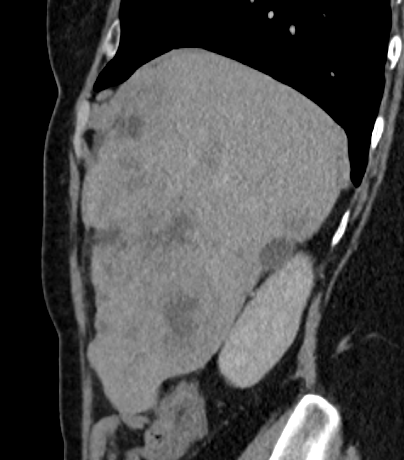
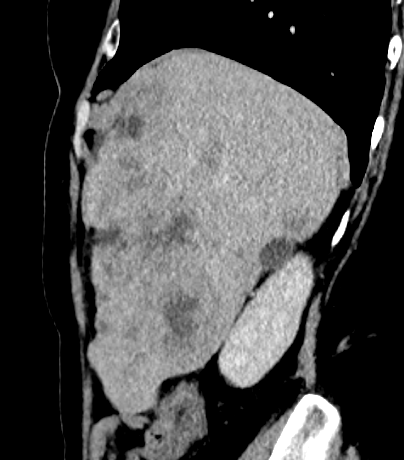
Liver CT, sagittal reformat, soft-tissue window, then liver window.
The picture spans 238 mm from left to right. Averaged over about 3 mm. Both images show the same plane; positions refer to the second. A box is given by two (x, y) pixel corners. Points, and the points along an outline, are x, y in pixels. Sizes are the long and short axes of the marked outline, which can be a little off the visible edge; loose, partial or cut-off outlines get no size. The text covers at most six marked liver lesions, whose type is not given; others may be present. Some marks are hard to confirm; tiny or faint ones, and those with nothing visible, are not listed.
Description: There are at least five marked areas on this plane; they are parts of at least four liver lesions. (1a) Large faintly hypoattenuating part, in the right lobe, at (162, 239). (1b) Mildly hypoattenuating part mostly in the right hepatic lobe, at (138, 109). (2) 1.8 x 1.6 cm rounded hypoattenuating focal lesion in the right hepatic lobe, posteriorly, within (282, 209)-(308, 235). (3) Ovoid hypoattenuating lesion, 1.4 x 0.9 cm, in the right liver lobe, within (203, 144)-(219, 167). (4) Hypoattenuating lesion in the right liver lobe, toward the front, at (102, 326). This plane passes near its edge. Part 1a measures about 60 HU against about 75 HU in the liver around it. Its outline is notched, as when neighboring lesions touch.
Conclusion: Multiple liver lesions in the right lobe. All are hypoattenuating to the liver.